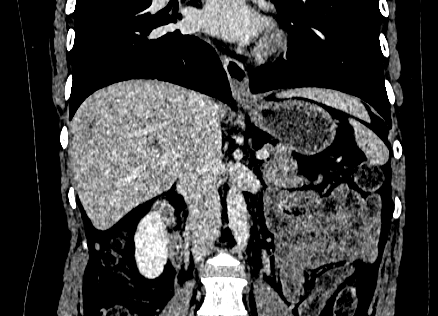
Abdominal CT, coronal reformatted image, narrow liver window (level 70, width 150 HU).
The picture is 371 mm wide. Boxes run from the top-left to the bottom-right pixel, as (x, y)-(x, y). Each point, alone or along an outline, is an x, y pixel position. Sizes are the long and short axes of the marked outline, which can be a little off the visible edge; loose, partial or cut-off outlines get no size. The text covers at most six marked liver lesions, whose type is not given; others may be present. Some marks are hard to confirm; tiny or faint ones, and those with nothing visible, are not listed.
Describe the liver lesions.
There is a hypoattenuating lesion in the right hepatic lobe.
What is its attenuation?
It is hypoattenuating to the liver parenchyma by about 25 HU (60 versus 85 HU).
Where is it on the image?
It lies at (90, 123).